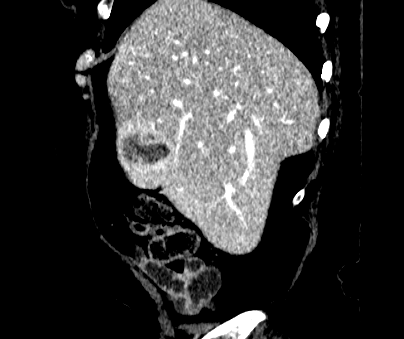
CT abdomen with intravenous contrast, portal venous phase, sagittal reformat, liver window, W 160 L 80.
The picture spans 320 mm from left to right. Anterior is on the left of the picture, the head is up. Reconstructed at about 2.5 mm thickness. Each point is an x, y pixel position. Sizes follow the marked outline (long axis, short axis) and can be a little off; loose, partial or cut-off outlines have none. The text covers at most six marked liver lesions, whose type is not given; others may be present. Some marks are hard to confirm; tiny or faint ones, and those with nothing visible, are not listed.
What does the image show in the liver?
This plane shows an oval hypoattenuating lesion in the right hepatic lobe, toward the front, about 37 x 25 mm.
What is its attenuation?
It measures about 60 HU against about 115 HU in the liver around it. It is partially enhancing, ranging from about 35 to 105 HU. It is well defined.